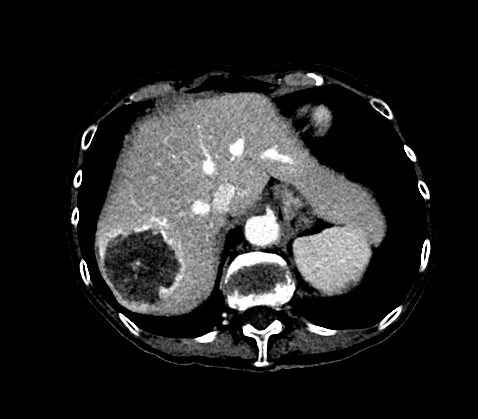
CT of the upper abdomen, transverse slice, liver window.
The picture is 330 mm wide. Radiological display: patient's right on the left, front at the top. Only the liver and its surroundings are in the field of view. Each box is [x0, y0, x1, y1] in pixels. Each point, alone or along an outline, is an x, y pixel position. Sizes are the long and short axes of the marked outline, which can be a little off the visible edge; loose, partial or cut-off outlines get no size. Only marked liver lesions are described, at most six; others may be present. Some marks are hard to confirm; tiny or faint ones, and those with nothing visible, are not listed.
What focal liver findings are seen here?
Hypoattenuating lesion in the right hepatic lobe, posteriorly, subcapsular.
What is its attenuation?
Its attenuation is about 55 HU; the adjacent liver is about 145 HU. It is well circumscribed.
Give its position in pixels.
It lies at (138, 265).